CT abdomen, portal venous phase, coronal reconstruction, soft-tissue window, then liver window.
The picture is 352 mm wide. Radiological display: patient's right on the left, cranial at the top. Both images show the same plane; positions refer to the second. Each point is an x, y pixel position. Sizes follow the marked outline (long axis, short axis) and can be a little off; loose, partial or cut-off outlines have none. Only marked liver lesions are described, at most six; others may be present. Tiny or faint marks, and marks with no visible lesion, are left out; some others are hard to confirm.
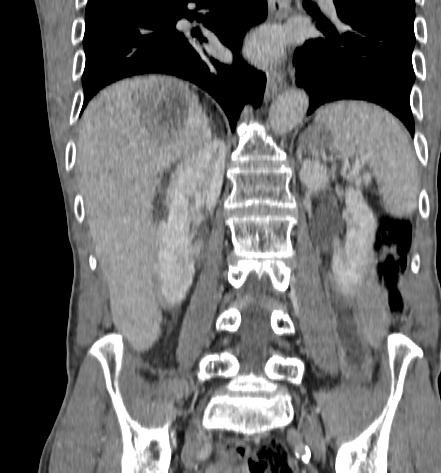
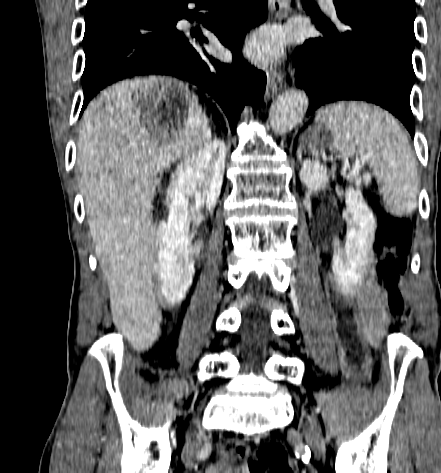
FINDINGS: This plane shows a rounded hypoattenuating mass lesion in the right lobe, about 51 by 45 mm. It is hypoattenuating to the liver parenchyma by about 40 HU (55 versus 95 HU). It enhances only in part, measuring from about 20 to 80 HU.
Impression: Rounded hypoattenuating mass lesion in the right lobe, 5.1 cm on this plane.